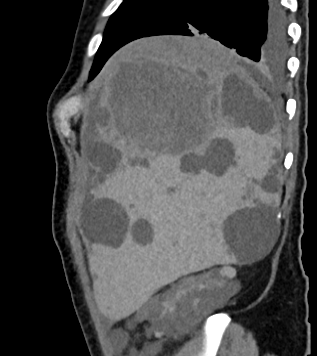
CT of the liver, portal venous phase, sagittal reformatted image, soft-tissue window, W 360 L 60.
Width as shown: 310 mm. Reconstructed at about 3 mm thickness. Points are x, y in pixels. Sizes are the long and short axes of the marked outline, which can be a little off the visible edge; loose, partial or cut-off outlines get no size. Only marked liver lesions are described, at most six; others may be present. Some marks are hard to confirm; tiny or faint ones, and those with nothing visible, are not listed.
Findings: This plane shows at least seven marked areas that join into one lesion outside it. (1a) Large hypoattenuating part in the right lobe, at (163, 109). (1b) 64 x 53 mm hypoattenuating part in the right hepatic lobe, subcapsular, at (250, 232). (1c) Lobulated hypoattenuating part in the right hepatic lobe, 77 x 47 mm overall, at (103, 221). (1d) Hypoattenuating part, 43 x 37 mm, mainly in the right lobe, at (104, 159). (1e) Lobulated hypoattenuating part, 26 x 24 mm overall, in the right liver lobe, toward the back, at (270, 183). (1f) 21 x 10 mm hypoattenuating part in the right lobe, at (143, 162). Part 1a is hypoattenuating to the liver parenchyma by about 35 HU (30 versus 65 HU). Its outline is notched, as when neighboring lesions touch.